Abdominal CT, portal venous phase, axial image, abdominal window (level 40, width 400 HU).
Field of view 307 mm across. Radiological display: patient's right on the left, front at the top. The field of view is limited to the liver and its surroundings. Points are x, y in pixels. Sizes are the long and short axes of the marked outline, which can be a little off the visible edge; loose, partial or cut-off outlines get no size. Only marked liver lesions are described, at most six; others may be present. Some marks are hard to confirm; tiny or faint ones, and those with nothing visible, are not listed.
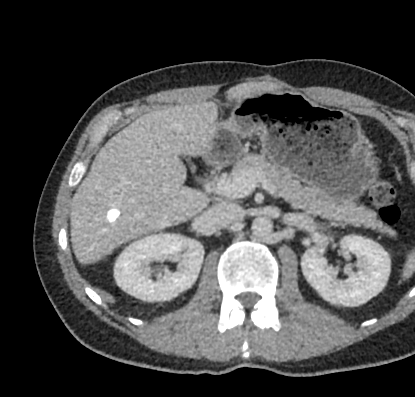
This slice shows a markedly hyperattenuating lesion in the right liver lobe, about 0.8 cm. At this size it is too small to characterize. It contains markedly hyperattenuating material (over 300 HU). Position: (112, 215).